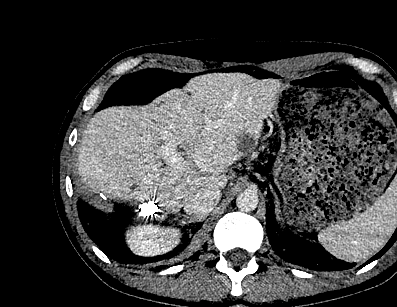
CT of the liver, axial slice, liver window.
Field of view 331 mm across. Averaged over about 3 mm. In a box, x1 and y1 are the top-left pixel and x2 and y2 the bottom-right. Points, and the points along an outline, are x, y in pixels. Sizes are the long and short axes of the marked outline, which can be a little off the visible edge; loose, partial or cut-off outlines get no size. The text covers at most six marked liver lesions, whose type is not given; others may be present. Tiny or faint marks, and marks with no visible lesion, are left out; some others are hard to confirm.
Description: This slice shows a rounded hypoattenuating lesion in the liver, about 1.9 x 1.6 cm. It is hypoattenuating to the liver parenchyma by about 45 HU (50 versus 95 HU). Its edge follows 242,133 250,134 255,141 253,150 248,154 244,154 237,149 237,137.
Conclusion: Rounded hypoattenuating lesion, 1.9 cm, in the liver.